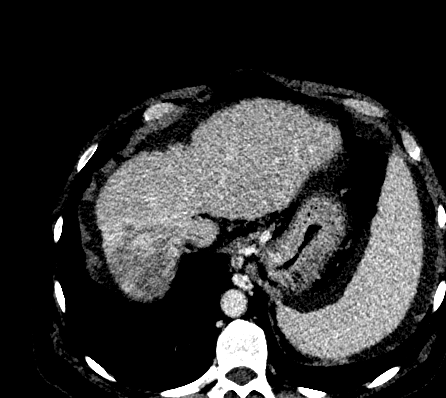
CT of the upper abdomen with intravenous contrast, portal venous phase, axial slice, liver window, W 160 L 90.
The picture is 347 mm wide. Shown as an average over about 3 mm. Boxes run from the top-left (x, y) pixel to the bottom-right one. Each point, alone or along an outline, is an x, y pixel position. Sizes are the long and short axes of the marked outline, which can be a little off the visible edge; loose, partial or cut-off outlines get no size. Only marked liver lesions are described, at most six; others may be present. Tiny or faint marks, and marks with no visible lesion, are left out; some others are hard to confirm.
On this image: A hypoattenuating mass lesion is seen mostly in the right hepatic lobe; it measures about 5.6 x 4.9 cm on this slice. Its attenuation is about 85 HU; the adjacent liver is about 110 HU. Its edge follows 128,226 131,226 135,229 155,227 168,236 171,263 167,282 162,289 142,290 131,285 124,284 118,279 113,267 113,262 109,254 109,250 121,240 126,233 126,228.
Impression: Hypoattenuating mass lesion mostly in the right hepatic lobe, 5.6 cm on this slice.